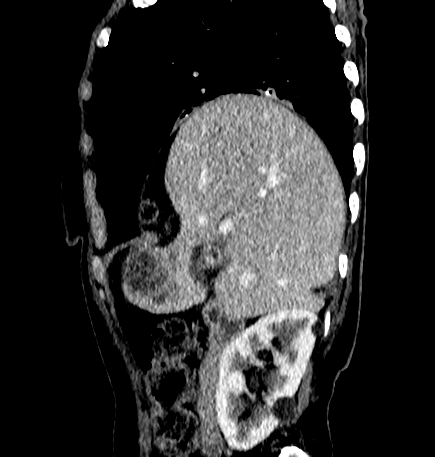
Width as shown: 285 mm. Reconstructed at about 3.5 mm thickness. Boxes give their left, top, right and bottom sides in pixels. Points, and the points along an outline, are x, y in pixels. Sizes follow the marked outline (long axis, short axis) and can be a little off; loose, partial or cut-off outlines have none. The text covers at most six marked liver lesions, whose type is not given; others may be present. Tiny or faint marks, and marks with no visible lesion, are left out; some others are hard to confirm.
Abdominal CT with intravenous contrast, portal venous phase, sagittal reformatted image, liver window, W 160 L 80.
Description: There is a rounded hypoattenuating lesion in the right lobe, toward the front, measuring about 42 x 35 mm. It measures about 50 HU against about 90 HU in the liver around it. It enhances only in part, measuring from about 25 to 85 HU. Position: left=125, top=249, right=177, bottom=303.
Impression: Rounded hypoattenuating lesion, 4.2 cm, in the right lobe.